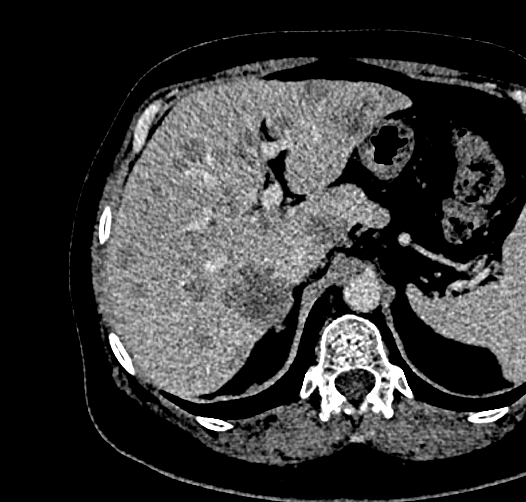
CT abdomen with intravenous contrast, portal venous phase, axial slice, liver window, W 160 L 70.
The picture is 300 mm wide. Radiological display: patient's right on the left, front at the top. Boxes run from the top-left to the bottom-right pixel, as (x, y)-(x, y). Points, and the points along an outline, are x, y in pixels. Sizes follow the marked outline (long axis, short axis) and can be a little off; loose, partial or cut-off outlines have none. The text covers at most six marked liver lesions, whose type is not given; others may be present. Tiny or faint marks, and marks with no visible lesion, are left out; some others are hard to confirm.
Findings: There are at least nine marked areas on this slice; they are parts of at least eight liver lesions. (1) 39 by 34 mm poorly enhancing, hypoattenuating mass lesion mainly in the right lobe, outline (247, 265) (270, 269) (277, 277) (286, 283) (289, 289) (289, 300) (286, 308) (280, 316) (269, 323) (259, 324) (250, 321) (228, 307) (222, 300) (221, 294) (223, 289) (234, 280) (237, 272). (2a) Mildly hypoattenuating part, in the left hepatic lobe, at (349, 116). (3) Oval hypoattenuating lesion, 23 by 17 mm, in the liver, outline (318, 215) (334, 216) (345, 223) (344, 231) (335, 242) (322, 244) (308, 233) (306, 224) (309, 218). (2b) 15 by 12 mm hypoattenuating part in the left hepatic lobe, abutting the liver capsule, outline (314, 82) (320, 82) (327, 86) (329, 92) (326, 99) (310, 101) (305, 97) (305, 86). (4) Faintly hypoattenuating focal lesion, in the liver, at (268, 223). This slice passes near its lower end. (5) Hypoattenuating lesion, 13 by 11 mm, in the right liver lobe, outline (191, 281) (200, 281) (206, 286) (207, 293) (202, 298) (195, 299) (187, 292) (185, 287). Lesion 1 is hypoattenuating to the liver parenchyma by about 30 HU (50 versus 80 HU).
Impression: Multiple liver lesions in both lobes. All are hypoattenuating to the liver.